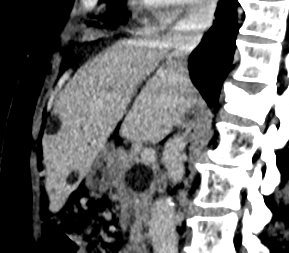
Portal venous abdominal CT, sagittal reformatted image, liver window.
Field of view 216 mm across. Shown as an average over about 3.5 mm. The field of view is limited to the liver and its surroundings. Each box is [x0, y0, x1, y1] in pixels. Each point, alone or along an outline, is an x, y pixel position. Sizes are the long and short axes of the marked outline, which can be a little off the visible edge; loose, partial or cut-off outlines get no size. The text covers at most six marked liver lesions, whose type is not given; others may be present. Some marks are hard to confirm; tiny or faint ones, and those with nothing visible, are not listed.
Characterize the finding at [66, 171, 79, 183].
Hypoattenuating lesion in the left hepatic lobe, about 1.2 x 0.9 cm. It is hypoattenuating to the liver parenchyma by about 70 HU (25 versus 95 HU). It is well circumscribed.
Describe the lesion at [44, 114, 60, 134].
Hypoattenuating lesion in the left liver lobe, subcapsular, about 1.6 x 1.3 cm. Its attenuation is about 20 HU; the adjacent liver is about 90 HU. It is well defined.